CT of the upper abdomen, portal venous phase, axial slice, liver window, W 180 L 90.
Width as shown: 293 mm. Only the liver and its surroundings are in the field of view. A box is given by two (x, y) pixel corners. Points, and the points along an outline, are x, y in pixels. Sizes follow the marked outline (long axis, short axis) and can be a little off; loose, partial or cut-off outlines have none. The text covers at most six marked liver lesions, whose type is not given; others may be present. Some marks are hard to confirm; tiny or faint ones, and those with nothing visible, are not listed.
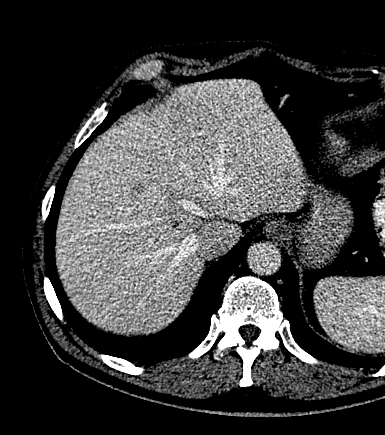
Description: Hypoattenuating lesion in the liver. It is larger on the slices below. Location on the image: (175, 224).
IMPRESSION: Hypoattenuating lesion in the liver on this slice.